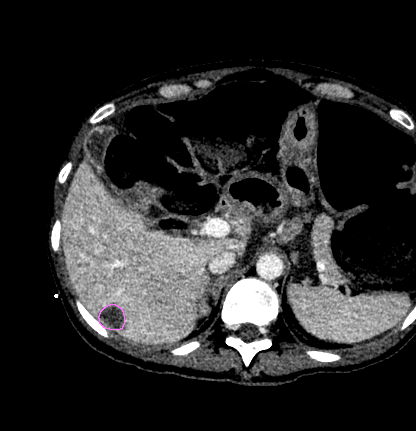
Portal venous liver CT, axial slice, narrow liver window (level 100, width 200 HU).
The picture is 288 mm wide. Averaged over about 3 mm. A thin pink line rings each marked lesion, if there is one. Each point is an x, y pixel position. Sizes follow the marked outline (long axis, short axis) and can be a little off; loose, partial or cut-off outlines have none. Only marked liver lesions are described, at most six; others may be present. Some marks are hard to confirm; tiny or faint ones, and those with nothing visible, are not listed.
On this image: Round poorly enhancing, hypoattenuating focal lesion in the right lobe, posteriorly, about 1.8 x 1.7 cm. It measures about 50 HU against about 130 HU in the liver around it.
Impression: Round poorly enhancing, hypoattenuating focal lesion in the right lobe, 1.8 cm on this slice.